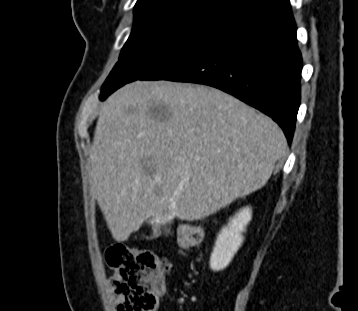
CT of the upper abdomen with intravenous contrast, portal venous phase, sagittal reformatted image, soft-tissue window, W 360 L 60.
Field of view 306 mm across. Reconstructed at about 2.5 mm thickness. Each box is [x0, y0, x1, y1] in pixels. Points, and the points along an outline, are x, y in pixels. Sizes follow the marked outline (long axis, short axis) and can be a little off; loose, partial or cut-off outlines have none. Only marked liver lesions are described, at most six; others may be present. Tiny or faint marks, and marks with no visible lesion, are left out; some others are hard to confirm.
This plane shows four marked liver lesions. (1) Oval poorly enhancing, hypoattenuating focal lesion, 26 by 19 mm, in the right lobe, outline 152,98 161,99 162,101 169,105 172,113 169,121 156,122 145,114 147,103 149,99. (2) Poorly enhancing, hypoattenuating lesion, in the right liver lobe, at (148, 169). (3) 13 by 10 mm hypoattenuating lesion in the right hepatic lobe, anteriorly, outline 126,105 135,106 137,109 136,114 135,115 126,114 124,111 124,106. (4) Hypoattenuating focal lesion, 9 mm, in the right liver lobe, outline 155,186 161,187 162,189 161,194 157,195 153,192 153,189. Lesion 1 measures about 40 HU against about 75 HU in the liver around it.